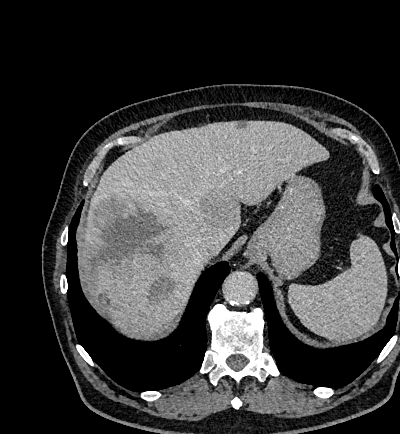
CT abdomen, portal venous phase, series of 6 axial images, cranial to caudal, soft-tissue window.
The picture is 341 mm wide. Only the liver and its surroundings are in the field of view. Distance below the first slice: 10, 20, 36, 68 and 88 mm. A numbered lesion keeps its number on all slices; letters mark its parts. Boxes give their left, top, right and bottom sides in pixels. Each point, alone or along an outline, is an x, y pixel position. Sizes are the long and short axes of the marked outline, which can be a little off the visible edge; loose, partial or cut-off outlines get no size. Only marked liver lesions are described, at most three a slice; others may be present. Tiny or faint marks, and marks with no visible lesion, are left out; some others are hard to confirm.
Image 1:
This slice shows three marked liver lesions. (1) Large hypoattenuating lesion mainly in the right lobe, at (137, 270). (2) 39 x 35 mm round hypoattenuating lesion mainly in the left lobe, within left=199, top=190, right=238, bottom=229. (3) 10 x 8 mm hypoattenuating focal lesion in the left lobe, within left=236, top=120, right=246, bottom=128. Lesion 1's attenuation is about 70 HU; the adjacent liver is about 95 HU. It enhances only in part, measuring from about 25 to 100 HU.
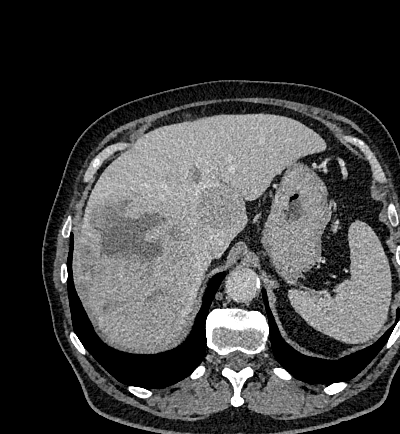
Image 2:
Three marked liver lesions are seen on this slice. (1) Hypoattenuating mass lesion, 134 x 98 mm, mainly in the right lobe, subcapsular, within left=79, top=198, right=191, bottom=351. (2) 43 x 38 mm hypoattenuating lesion mostly in the left hepatic lobe, within left=198, top=187, right=242, bottom=229. (4) Oval hypoattenuating, poorly enhancing focal lesion, 12 x 8 mm, in the left hepatic lobe, within left=191, top=167, right=200, bottom=181. Lesion 1's attenuation is about 70 HU; the adjacent liver is about 95 HU. It is partially enhancing, ranging from about 20 to 100 HU.
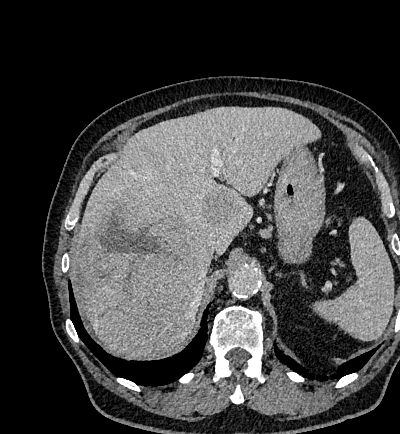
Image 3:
Two marked liver lesions are seen on this slice. (1) Ovoid faintly hypoattenuating lesion, 138 x 101 mm, mainly in the right lobe, within left=81, top=192, right=199, bottom=350. (2) Hypoattenuating mass lesion, 32 x 31 mm, mostly in the left hepatic lobe, within left=203, top=190, right=239, bottom=225. Lesion 1's attenuation is about 75 HU; the adjacent liver is about 90 HU. It enhances only in part, measuring from about 25 to 100 HU.
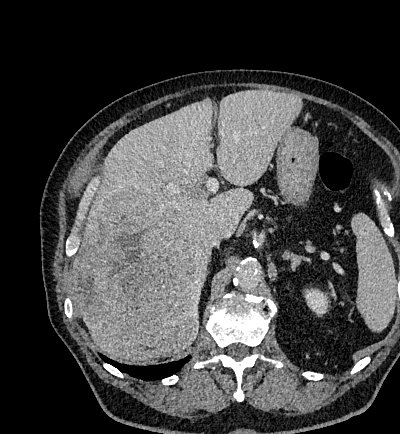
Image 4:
(1) A hypoattenuating mass lesion is seen mostly in the right hepatic lobe, subcapsular; it measures about 152 x 102 mm on this slice. It is hypoattenuating to the liver parenchyma by about 20 HU (75 versus 95 HU). It lies within left=73, top=188, right=196, bottom=364.
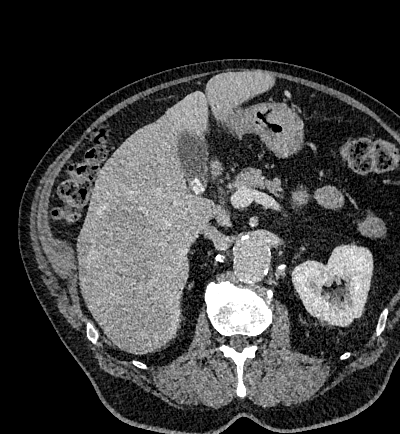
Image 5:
(1) This slice shows a heterogeneously enhancing mass lesion in the right lobe, about 128 x 72 mm. It lies within left=79, top=198, right=175, bottom=346.
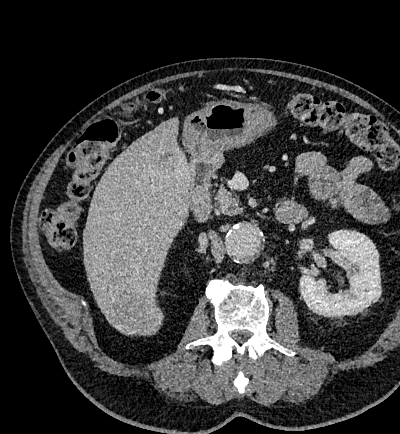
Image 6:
Two focal liver lesions are marked on this slice. (1) Hypoattenuating lesion, in the right hepatic lobe, posteriorly, at (132, 310). This slice passes near its lower end. (5) Faintly hypoattenuating lesion, in the liver, at (167, 161). Lesion 1's attenuation is about 70 HU; the adjacent liver is about 90 HU.
Conclusion: These slices show five marked liver lesions in both lobes.